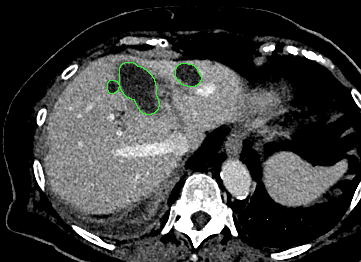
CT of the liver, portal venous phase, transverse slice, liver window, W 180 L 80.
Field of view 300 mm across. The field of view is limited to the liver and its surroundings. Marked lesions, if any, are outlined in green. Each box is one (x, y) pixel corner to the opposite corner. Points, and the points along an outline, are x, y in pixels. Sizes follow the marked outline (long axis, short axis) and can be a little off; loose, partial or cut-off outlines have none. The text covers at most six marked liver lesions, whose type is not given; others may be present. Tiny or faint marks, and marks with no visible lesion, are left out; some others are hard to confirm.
- Findings: This slice shows three marked areas, which belong to two liver lesions. (1a) Ovoid hypoattenuating part, 47 by 27 mm, in the liver, at (136, 83). (2) Hypoattenuating focal lesion, 22 by 17 mm, in the left lobe, at (187, 74). (1b) 10 by 9 mm round hypoattenuating part in the liver, at (113, 86).
- Appearance: Part 1a's attenuation is about 20 HU; the adjacent liver is about 85 HU.
- Impression: Multiple liver lesions, up to 4.7 cm here. All are hypoattenuating to the liver.